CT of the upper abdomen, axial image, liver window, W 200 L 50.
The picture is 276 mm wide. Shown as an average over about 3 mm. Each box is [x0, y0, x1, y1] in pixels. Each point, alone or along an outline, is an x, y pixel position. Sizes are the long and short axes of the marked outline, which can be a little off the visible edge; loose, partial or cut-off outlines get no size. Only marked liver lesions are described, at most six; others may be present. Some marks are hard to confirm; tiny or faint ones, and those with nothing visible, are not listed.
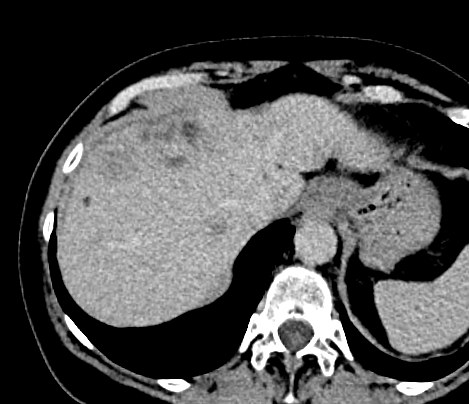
- Findings: This slice shows three marked liver lesions. (1) Large mildly hypoattenuating mass mostly in the right hepatic lobe, at (163, 137). It is larger on the slices below. (2) Hypoattenuating focal lesion in the right liver lobe, at (217, 226). This slice passes near its lower end. (3) 0.6 cm hypoattenuating focal lesion in the right lobe, within [82, 196, 90, 205]. Lesion 3 is too small to characterize.
- Appearance: Lesion 1 is hypoattenuating to the liver parenchyma by about 15 HU (60 versus 75 HU).
- Impression: Multiple liver lesions in the right lobe. All are hypoattenuating to the liver.